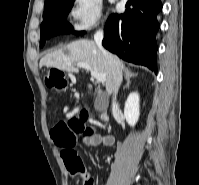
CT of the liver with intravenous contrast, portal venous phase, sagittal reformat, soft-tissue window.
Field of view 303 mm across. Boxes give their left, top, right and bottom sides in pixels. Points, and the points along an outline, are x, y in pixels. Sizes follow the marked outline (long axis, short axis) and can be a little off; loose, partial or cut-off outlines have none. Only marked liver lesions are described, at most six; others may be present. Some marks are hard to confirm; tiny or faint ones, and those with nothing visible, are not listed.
On this image: This plane shows an ovoid hypoattenuating, poorly enhancing focal lesion in the left hepatic lobe, about 14 by 10 mm. It is hypoattenuating to the liver parenchyma by about 70 HU (50 versus 120 HU). Outline: (63, 49) (68, 49) (70, 50) (70, 54) (69, 55) (66, 55) (64, 54) (62, 50).
Impression: Ovoid hypoattenuating, poorly enhancing focal lesion in the left hepatic lobe, up to 1.4 cm here.